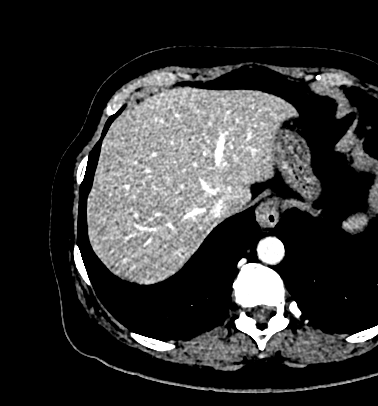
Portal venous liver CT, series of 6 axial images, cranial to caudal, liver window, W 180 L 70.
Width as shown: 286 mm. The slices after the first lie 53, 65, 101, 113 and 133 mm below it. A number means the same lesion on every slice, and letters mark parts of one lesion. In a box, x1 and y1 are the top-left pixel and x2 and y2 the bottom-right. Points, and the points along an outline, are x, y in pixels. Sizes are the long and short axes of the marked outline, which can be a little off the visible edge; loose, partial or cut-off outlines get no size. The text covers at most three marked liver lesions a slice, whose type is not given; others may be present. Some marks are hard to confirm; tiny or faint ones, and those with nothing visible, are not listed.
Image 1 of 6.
No focal liver lesion is marked on this slice. The liver measures about 100 HU.
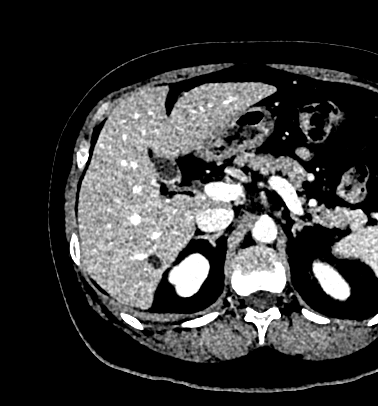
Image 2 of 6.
(1) This slice shows an oval hypoattenuating lesion in the right liver lobe, posteriorly, about 1.2 x 0.9 cm. It measures about 15 HU against about 100 HU in the liver around it. It is well circumscribed. Position: x1=148 y1=255 x2=161 y2=268.
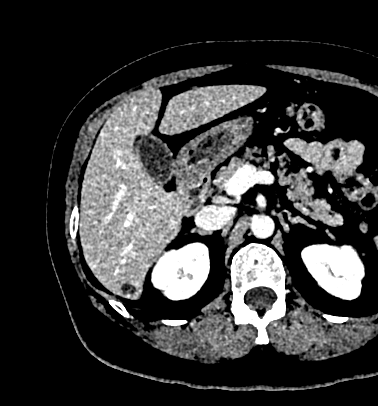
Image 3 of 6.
(2) This slice shows a hypoattenuating lesion in the right lobe, posteriorly, about 1.2 x 0.9 cm. It measures about 10 HU against about 95 HU in the liver around it. It is well defined. Position: x1=122 y1=283 x2=135 y2=294.
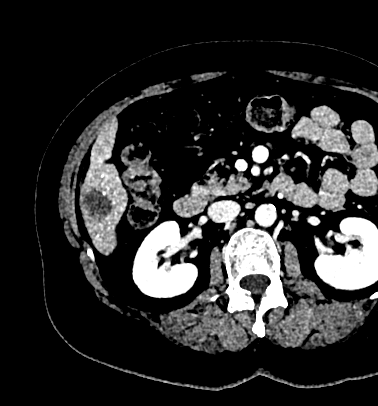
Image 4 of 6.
(3) A hypoattenuating, poorly enhancing focal lesion is seen in the right lobe. This slice passes near its upper end. It measures about 35 HU against about 100 HU in the liver around it. It lies at (99, 204).
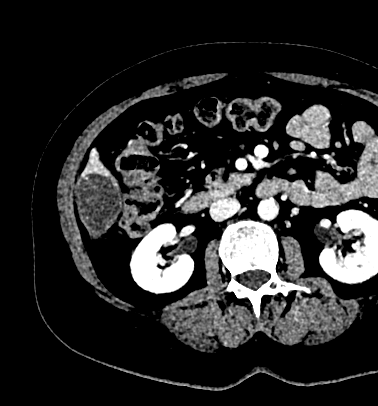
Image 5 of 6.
(3) An ovoid lesion is seen in the right liver lobe, abutting the liver capsule; it measures about 4.1 x 3.2 cm on this slice. It lies within x1=77 y1=176 x2=121 y2=228.
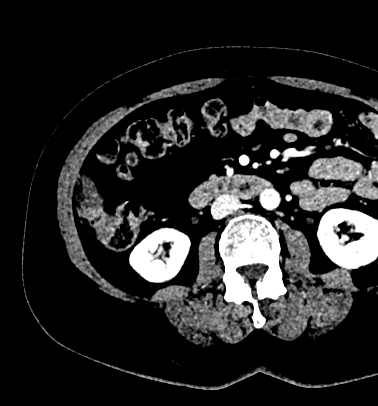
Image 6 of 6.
(3) Focal lesion in the right hepatic lobe, abutting the liver capsule. It is larger on the slices above. Position: (90, 199).
IMPRESSION: Three liver lesions are marked in the scan in the right lobe.